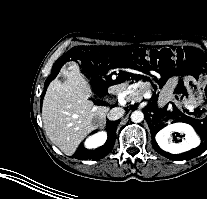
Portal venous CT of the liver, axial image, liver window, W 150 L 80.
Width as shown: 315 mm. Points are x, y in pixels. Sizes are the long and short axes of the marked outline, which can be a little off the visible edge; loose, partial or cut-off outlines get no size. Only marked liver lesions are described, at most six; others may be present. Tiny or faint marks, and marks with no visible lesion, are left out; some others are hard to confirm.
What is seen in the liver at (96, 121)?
Rounded hypoattenuating lesion in the right liver lobe, about 21 x 18 mm. Its attenuation is about 80 HU; the adjacent liver is about 110 HU.
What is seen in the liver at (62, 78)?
Hypoattenuating lesion in the right hepatic lobe, about 13 x 12 mm. It is hypoattenuating to the liver parenchyma by about 45 HU (70 versus 115 HU).
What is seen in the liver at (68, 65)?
Hypoattenuating focal lesion in the right lobe, toward the front. It is hypoattenuating to the liver parenchyma by about 30 HU (80 versus 110 HU).